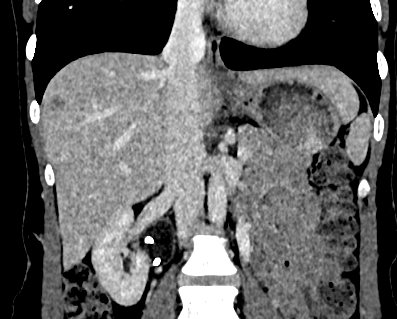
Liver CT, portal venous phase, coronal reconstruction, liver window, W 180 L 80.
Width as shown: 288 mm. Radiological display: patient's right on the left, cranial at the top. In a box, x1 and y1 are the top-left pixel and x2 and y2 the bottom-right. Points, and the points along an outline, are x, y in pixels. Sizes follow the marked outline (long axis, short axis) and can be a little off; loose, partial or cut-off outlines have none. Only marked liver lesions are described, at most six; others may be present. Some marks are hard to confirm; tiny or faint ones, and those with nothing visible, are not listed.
- Findings: A hypoattenuating lesion is seen in the right liver lobe; it measures about 11 by 8 mm on this plane.
- Appearance: It measures about 65 HU against about 100 HU in the liver around it.
- Position: x1=51 y1=96 x2=63 y2=109.
- Impression: Hypoattenuating lesion in the right liver lobe, up to 1.1 cm here.